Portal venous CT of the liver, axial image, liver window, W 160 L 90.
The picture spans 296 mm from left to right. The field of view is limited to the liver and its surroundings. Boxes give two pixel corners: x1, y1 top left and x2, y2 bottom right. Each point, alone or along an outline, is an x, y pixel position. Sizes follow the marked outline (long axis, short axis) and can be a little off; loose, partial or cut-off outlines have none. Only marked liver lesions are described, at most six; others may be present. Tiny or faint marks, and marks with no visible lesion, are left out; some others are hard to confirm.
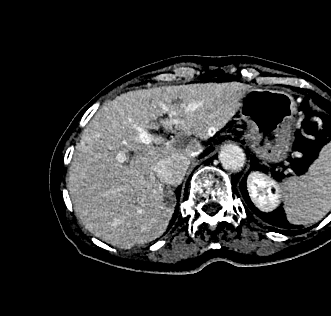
FINDINGS: Three marked liver lesions are seen on this slice. (1) Hypoattenuating focal lesion in the liver, at (181, 141). This slice passes near its upper end. (2) Hypoattenuating lesion, in the liver, subcapsular, at (169, 200). (3) 6 mm hyperattenuating lesion in the liver, subcapsular, within x1=209 y1=129 x2=214 y2=134. At this size, lesion 3 is too small to characterize. Lesion 1 is hypoattenuating to the liver parenchyma by about 30 HU (70 versus 100 HU).
Summary: Multiple liver lesions.